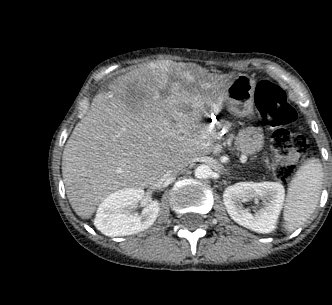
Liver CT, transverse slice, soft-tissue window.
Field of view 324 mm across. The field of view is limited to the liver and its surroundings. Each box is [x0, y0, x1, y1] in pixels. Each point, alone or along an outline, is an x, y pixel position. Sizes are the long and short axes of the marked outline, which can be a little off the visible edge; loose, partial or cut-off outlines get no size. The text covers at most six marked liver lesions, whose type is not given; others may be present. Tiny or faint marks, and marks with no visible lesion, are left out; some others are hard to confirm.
One marked liver lesion appears as at least two separate parts on this slice. (1a) Large hypoattenuating part, mainly in the left lobe, at (135, 93). (1b) 1.5 x 1.1 cm ovoid hypoattenuating part in the left liver lobe, within [178, 102, 192, 112]. Part 1a measures about 60 HU against about 85 HU in the liver around it. It may consist of adjoining lesions.